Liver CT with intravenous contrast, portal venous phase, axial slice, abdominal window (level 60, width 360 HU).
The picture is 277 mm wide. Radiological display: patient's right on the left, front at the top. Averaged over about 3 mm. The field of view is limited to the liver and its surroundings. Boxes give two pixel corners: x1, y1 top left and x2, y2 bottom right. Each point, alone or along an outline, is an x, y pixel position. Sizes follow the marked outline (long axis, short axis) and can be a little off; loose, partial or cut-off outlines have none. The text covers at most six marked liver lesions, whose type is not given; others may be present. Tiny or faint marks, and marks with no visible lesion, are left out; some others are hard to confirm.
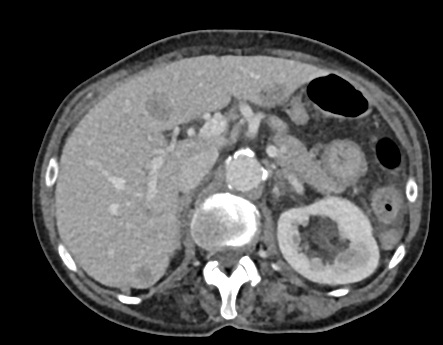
{"findings": "Three marked liver lesions are seen on this slice. (1) Hypoattenuating focal lesion, 19 by 14 mm, in the liver, within x1=146 y1=93 x2=172 y2=120. (2) Oval hypoattenuating focal lesion, 17 by 11 mm, in the left liver lobe, within x1=259 y1=85 x2=285 y2=103. (3) 9 mm hypoattenuating focal lesion in the right liver lobe, toward the back, within x1=137 y1=268 x2=150 y2=281.", "appearance": "Lesion 1 is hypoattenuating to the liver parenchyma by about 30 HU (75 versus 105 HU).", "impression": "Multiple liver lesions in both lobes, up to 1.9 cm here. All are hypoattenuating to the liver."}